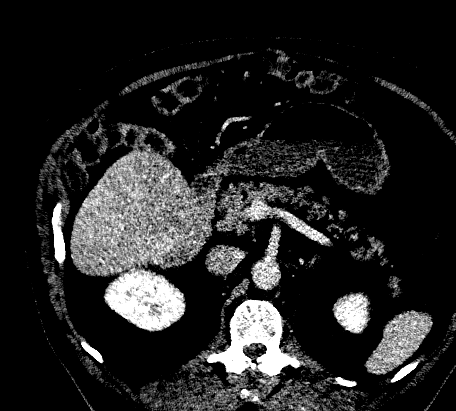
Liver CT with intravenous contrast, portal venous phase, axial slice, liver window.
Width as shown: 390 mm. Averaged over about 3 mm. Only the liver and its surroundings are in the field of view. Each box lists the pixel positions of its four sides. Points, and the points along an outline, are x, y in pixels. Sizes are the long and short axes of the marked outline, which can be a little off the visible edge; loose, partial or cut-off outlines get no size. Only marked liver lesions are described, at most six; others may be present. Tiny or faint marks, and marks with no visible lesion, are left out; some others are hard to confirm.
Hypoattenuating, poorly enhancing lesion mainly in the right lobe. It is larger on the slices above. It measures about 60 HU against about 95 HU in the liver around it. Location on the image: (181, 255).